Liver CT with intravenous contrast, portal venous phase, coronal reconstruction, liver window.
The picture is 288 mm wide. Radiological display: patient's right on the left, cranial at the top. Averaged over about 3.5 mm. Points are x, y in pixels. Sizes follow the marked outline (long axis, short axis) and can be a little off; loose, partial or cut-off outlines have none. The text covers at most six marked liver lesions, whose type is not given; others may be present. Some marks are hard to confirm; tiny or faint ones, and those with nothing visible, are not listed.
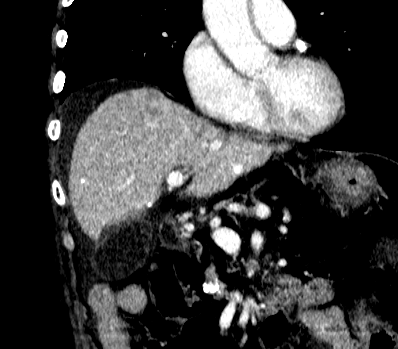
There is a mildly hypoattenuating focal lesion in the liver. Its attenuation is about 85 HU; the adjacent liver is about 100 HU. Position: (153, 98).